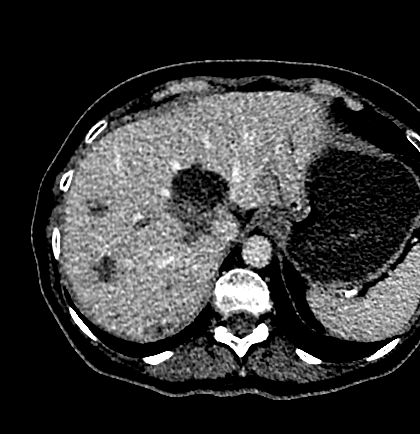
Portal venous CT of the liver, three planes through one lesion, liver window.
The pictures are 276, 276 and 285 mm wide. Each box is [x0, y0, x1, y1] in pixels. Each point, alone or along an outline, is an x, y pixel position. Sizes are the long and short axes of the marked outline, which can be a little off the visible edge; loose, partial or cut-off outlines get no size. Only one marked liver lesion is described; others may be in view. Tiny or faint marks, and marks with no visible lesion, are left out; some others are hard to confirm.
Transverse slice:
A rounded hypoattenuating, poorly enhancing focal lesion is seen in the right lobe; it measures about 1.9 x 1.7 cm on this slice. Its attenuation is about 45 HU; the adjacent liver is about 105 HU. Position: [93, 255, 119, 282].
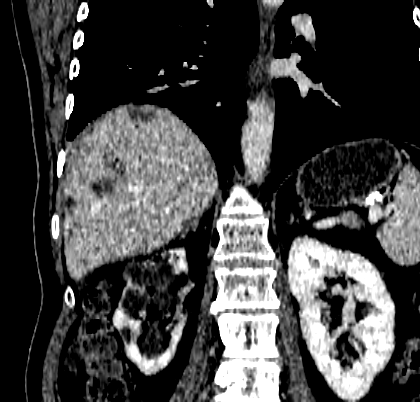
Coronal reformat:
It lies at (107, 185).
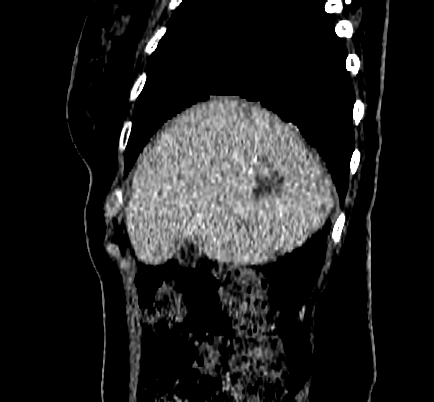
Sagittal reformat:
2.4 x 1.8 cm. It lies within [254, 165, 282, 197].
Conclusion: Rounded hypoattenuating, poorly enhancing focal lesion in the right lobe.